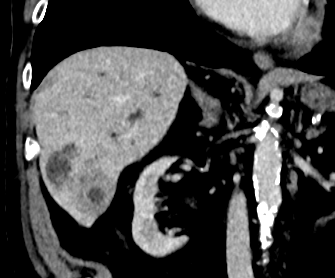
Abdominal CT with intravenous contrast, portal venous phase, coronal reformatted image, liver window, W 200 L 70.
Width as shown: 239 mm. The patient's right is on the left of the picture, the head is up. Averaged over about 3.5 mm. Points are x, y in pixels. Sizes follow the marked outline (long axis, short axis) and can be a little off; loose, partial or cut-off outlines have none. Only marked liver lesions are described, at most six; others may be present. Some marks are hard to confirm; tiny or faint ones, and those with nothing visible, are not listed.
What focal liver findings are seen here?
A hypoattenuating mass lesion is seen in the right hepatic lobe; it measures about 56 by 32 mm on this plane.
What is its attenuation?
Its attenuation is about 70 HU; the adjacent liver is about 105 HU. It is partially enhancing, ranging from about 30 to 100 HU.